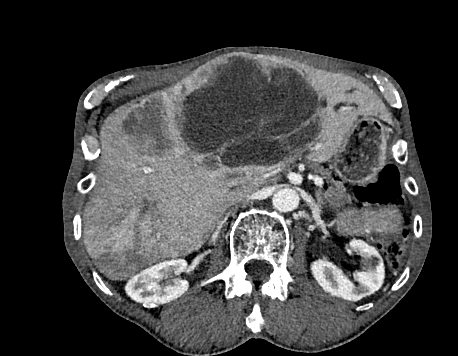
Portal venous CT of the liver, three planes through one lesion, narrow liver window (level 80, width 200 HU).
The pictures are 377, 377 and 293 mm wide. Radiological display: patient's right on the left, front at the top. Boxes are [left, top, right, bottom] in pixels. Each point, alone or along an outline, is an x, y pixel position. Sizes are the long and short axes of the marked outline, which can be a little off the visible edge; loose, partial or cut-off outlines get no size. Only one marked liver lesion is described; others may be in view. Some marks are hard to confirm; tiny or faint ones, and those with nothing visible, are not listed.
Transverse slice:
A hypoattenuating mass is seen mainly in the left lobe; it measures about 11.9 x 9.2 cm on this slice. It is hypoattenuating to the liver parenchyma by about 65 HU (30 versus 95 HU). Position: [177, 57, 320, 169].
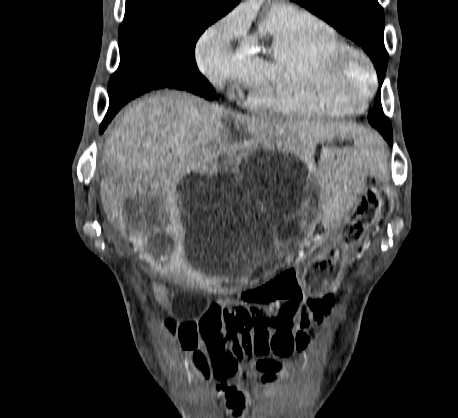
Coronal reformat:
12.7 x 11.1 cm. Position: [177, 146, 320, 288].
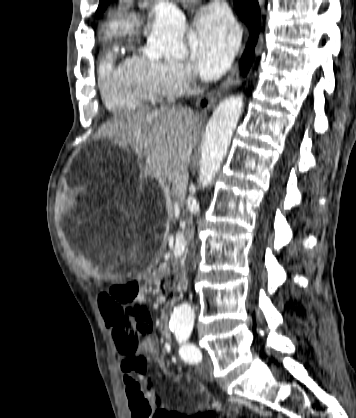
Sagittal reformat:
11.8 x 8.8 cm. Position: [59, 139, 166, 274].
Conclusion: The lesion has a longest axial diameter of 147 mm over all slices, spans 124 mm from top to bottom and holds about 720 mL.